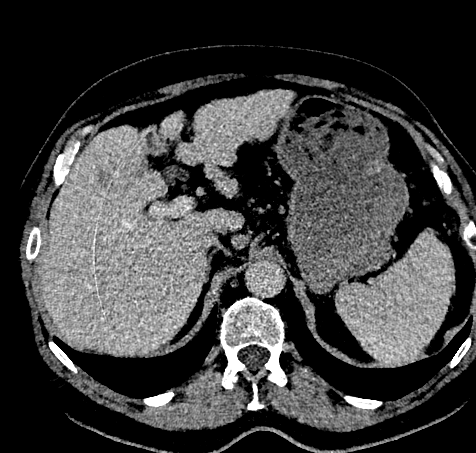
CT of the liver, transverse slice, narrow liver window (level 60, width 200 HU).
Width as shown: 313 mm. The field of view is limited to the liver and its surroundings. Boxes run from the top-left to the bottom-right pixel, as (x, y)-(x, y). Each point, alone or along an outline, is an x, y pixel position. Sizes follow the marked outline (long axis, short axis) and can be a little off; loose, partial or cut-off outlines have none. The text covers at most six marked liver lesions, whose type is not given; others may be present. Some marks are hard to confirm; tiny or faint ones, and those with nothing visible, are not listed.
FINDINGS: A heterogeneous lesion is seen mainly in the right lobe. Position: (108, 175).
Conclusion: Heterogeneous lesion mainly in the right lobe.